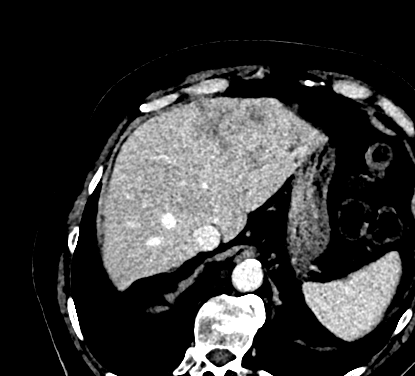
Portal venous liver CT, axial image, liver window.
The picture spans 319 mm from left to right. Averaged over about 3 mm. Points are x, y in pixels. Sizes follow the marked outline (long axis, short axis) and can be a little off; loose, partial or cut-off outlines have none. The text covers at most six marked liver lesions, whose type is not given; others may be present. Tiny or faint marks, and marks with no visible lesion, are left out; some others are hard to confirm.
{"findings": "This slice shows two marked areas that join into one lesion outside it. (1a) Slightly hypoattenuating part, in the left lobe, at (217, 123). This slice passes near its upper end. (1b) Hypoattenuating part in the left hepatic lobe, at (255, 163). It is larger on the slices below.", "appearance": "Part 1a's attenuation is about 80 HU; the adjacent liver is about 95 HU. Its outline is notched, as when neighboring lesions touch."}